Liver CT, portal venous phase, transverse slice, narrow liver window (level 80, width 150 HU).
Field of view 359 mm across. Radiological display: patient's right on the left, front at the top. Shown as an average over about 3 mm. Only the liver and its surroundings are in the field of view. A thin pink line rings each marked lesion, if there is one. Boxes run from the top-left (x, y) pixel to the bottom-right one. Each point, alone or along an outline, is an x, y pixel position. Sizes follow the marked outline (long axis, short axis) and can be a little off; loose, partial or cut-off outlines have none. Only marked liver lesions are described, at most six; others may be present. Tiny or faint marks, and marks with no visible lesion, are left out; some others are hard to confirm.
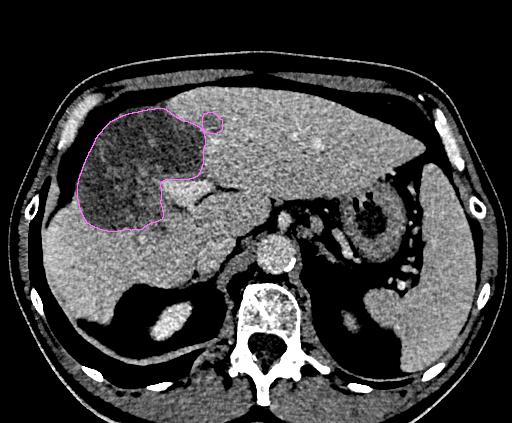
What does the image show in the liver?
One marked liver lesion appears as two separate parts on this slice. (1a) Hypoattenuating, poorly enhancing part, 10.3 x 7.2 cm, mainly in the right lobe, subcapsular, at (119, 188). (1b) 1.5 x 1.3 cm round hypoattenuating part in the left hepatic lobe, at (211, 123).
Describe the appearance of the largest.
Part 1a's attenuation is about 40 HU; the adjacent liver is about 95 HU.